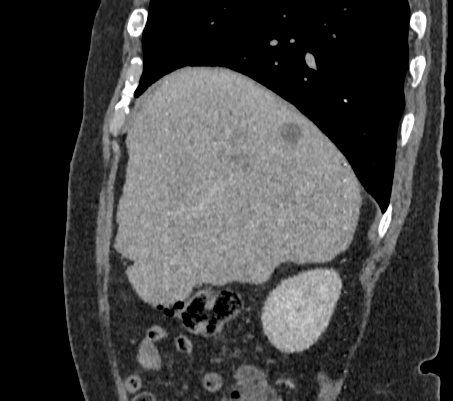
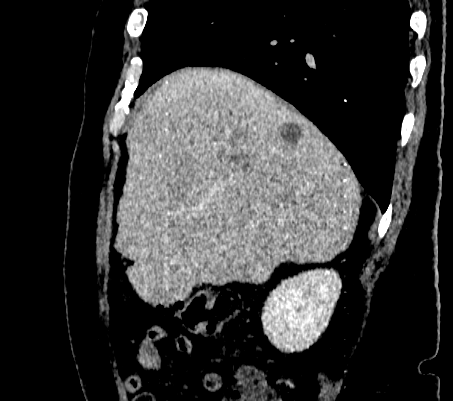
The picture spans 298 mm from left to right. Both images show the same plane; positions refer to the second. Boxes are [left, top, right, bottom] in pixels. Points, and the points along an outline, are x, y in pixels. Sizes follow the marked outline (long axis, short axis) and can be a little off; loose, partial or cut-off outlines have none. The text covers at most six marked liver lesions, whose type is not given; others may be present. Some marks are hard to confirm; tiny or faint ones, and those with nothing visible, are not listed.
Abdominal CT, sagittal reconstruction, shown in an abdominal window and a narrow liver window.
- Findings: This plane shows at least two marked liver lesions. (1) Hypoattenuating lesion, in the right hepatic lobe, at (239, 159). (2) 16 by 15 mm round hypoattenuating focal lesion in the right liver lobe, toward the back, outline 285,123 296,123 301,129 300,137 293,145 289,145 284,142 281,137 280,129.
- Appearance: Lesion 1's attenuation is about 60 HU; the adjacent liver is about 85 HU. Its outline is notched, as when neighboring lesions touch.
- Impression: Multiple liver lesions in the right lobe.